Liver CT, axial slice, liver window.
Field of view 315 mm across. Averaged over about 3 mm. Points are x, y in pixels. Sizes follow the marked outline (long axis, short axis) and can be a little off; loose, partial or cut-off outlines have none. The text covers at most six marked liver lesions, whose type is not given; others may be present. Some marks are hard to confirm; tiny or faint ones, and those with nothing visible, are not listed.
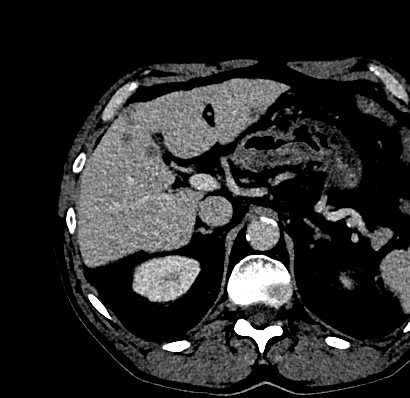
Four focal liver lesions are marked on this slice. (1) Round hypoattenuating lesion, 1.0 x 0.9 cm, in the right lobe, at (151, 151). (2) Hypoattenuating lesion, 0.9 cm, in the right liver lobe, at (126, 138). (3) Hypoattenuating lesion, 0.8 cm, in the left liver lobe, at (254, 113). (4) Hypoattenuating focal lesion, in the right liver lobe, at (128, 115). This slice passes near its upper end. At this size, lesions 2 and 3 are too small to characterize. Lesion 1's attenuation is about 55 HU; the adjacent liver is about 85 HU.